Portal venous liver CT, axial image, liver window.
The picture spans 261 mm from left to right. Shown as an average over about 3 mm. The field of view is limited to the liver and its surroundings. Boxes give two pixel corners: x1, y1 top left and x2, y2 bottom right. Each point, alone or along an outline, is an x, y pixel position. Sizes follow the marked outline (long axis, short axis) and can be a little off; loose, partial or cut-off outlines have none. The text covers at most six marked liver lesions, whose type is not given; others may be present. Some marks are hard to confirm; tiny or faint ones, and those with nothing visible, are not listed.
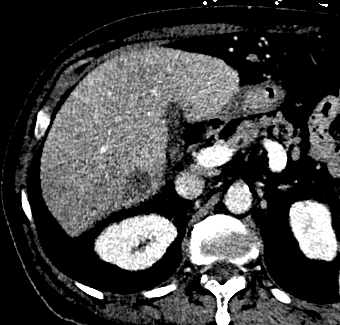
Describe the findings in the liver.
A poorly enhancing, hypoattenuating mass lesion is seen mostly in the right hepatic lobe. It is larger on the slices above.
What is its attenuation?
It is hypoattenuating to the liver parenchyma by about 40 HU (45 versus 85 HU).
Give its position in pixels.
Position: (140, 183).